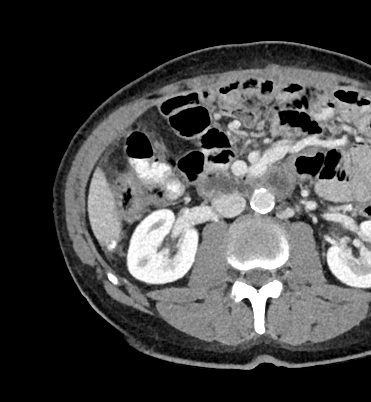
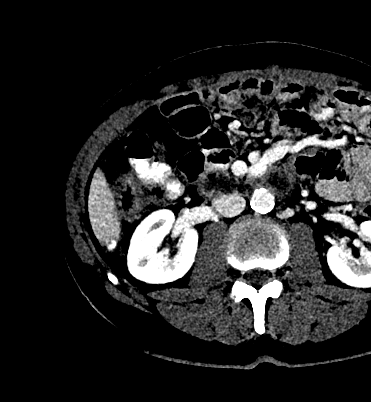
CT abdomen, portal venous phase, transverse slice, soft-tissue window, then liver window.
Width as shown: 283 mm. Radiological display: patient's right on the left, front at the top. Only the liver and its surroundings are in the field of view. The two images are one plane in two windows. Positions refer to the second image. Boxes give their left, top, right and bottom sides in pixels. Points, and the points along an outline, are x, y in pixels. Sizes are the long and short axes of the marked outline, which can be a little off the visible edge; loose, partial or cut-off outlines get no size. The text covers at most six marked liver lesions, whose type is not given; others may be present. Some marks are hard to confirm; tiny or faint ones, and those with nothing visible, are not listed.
{"findings": "This slice shows a lesion in the right hepatic lobe. It is larger on the slices above.", "position": "(111, 246).", "impression": "Lesion in the right hepatic lobe on this slice."}